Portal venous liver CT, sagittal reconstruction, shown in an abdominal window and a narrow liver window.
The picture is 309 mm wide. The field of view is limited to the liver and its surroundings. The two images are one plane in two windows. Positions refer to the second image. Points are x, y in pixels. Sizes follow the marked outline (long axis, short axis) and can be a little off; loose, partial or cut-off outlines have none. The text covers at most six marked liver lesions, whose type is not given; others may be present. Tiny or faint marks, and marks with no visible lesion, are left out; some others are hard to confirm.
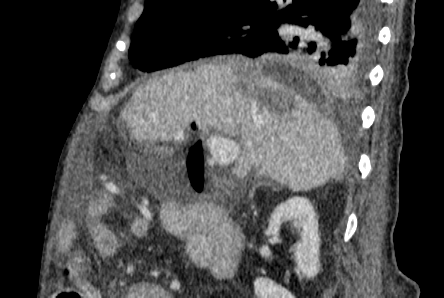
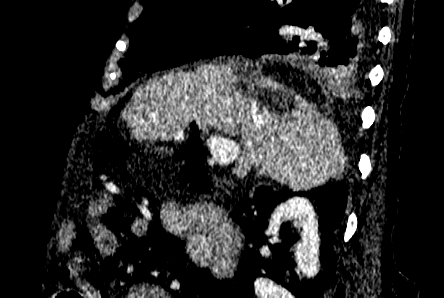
{"findings": "A hypoattenuating lesion is seen in the right lobe.", "appearance": "It measures about 50 HU against about 95 HU in the liver around it. It is partially enhancing, ranging from about 20 to 95 HU.", "position": "It lies at (279, 98).", "impression": "Hypoattenuating lesion in the right lobe."}